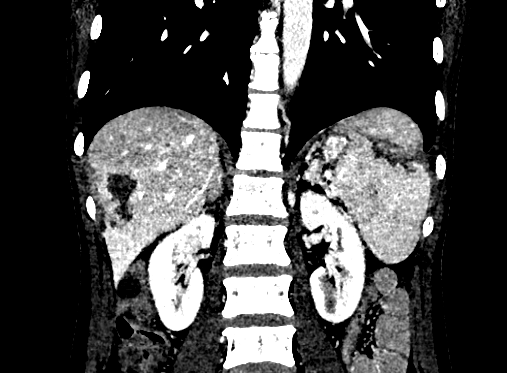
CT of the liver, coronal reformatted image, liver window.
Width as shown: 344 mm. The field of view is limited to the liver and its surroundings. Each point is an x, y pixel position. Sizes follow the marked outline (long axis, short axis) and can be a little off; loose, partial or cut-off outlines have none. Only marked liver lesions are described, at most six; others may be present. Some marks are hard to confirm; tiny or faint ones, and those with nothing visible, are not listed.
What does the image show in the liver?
Lobulated hypoattenuating mass lesion in the right lobe, about 38 x 19 mm overall.
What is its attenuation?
It is hypoattenuating to the liver parenchyma by about 90 HU (60 versus 150 HU). It is heterogeneous. It may consist of adjoining lesions. Its margin is well defined.